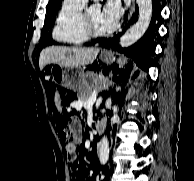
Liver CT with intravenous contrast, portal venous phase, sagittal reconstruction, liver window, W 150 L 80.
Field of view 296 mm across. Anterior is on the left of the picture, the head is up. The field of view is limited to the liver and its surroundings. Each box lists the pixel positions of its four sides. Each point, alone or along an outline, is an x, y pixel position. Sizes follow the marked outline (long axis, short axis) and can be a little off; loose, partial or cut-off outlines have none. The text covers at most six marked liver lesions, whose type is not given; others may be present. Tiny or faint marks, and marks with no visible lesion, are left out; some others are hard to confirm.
Description: Hypoattenuating lesion in the left lobe, about 16 by 13 mm. It is hypoattenuating to the liver parenchyma by about 20 HU (75 versus 95 HU). Outline: (67, 50) (71, 50) (73, 51) (74, 55) (73, 55) (72, 57) (66, 57) (65, 55) (65, 51).
IMPRESSION: Hypoattenuating lesion, 1.6 cm, in the left lobe.